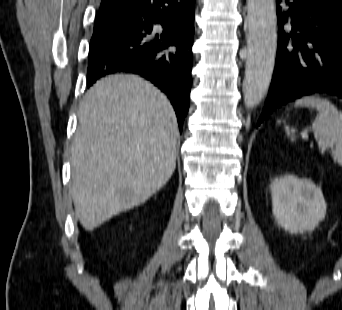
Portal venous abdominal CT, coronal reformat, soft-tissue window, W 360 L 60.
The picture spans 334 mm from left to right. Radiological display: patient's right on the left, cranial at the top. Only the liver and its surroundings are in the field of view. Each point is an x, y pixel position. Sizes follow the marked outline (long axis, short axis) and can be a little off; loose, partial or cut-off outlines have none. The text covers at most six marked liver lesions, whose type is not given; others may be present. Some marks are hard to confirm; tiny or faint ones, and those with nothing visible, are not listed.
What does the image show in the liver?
A rounded hypoattenuating lesion is seen in the right lobe; it measures about 2.3 x 1.9 cm on this plane.
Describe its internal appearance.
It measures about 65 HU against about 90 HU in the liver around it.